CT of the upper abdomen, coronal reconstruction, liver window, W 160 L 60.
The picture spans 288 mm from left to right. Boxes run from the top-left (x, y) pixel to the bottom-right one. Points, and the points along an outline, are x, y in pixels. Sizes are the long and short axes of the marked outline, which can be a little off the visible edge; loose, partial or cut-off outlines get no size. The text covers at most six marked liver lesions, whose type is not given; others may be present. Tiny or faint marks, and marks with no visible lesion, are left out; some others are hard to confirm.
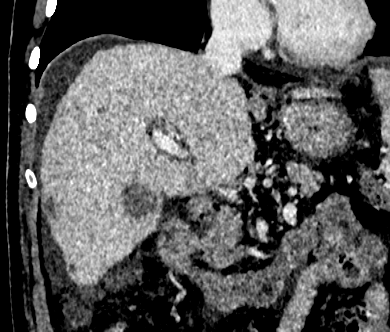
Three focal liver lesions are marked on this plane. (1) 31 by 26 mm rounded hypoattenuating lesion mainly in the right lobe, within (122, 180) to (157, 218). (2) Hypoattenuating lesion, in the right lobe, at (51, 208). (3) Hypoattenuating lesion, 6 mm, in the right liver lobe, within (69, 264) to (75, 270). Lesion 3 is too small to characterize. Lesion 1 is hypoattenuating to the liver parenchyma by about 45 HU (40 versus 85 HU).